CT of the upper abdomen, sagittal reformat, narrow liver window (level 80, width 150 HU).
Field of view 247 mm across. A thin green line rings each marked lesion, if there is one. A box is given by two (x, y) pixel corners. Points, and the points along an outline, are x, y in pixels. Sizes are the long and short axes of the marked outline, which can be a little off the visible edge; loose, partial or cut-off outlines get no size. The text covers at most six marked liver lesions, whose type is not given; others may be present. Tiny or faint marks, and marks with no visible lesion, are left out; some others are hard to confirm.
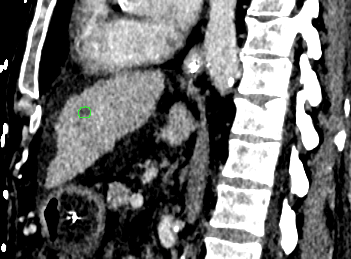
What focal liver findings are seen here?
A hypoattenuating lesion is seen in the left liver lobe; it measures about 8 mm on this plane. At this size it is too small to characterize.